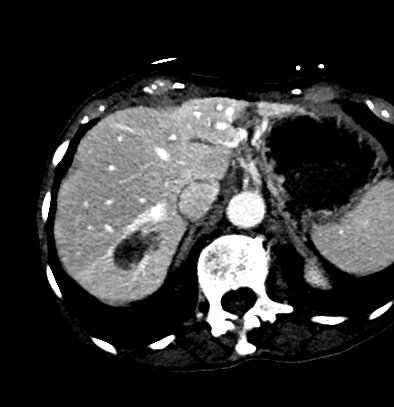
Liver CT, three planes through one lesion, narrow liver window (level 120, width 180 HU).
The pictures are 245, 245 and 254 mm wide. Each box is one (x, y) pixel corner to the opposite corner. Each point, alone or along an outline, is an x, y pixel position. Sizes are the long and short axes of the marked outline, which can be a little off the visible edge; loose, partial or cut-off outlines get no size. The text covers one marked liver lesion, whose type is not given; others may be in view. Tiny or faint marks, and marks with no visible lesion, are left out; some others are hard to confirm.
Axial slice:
This slice shows an ovoid hypoattenuating lesion in the right lobe, about 32 x 18 mm. It measures about 60 HU against about 145 HU in the liver around it. Its attenuation is heterogeneous, from about 35 to 95 HU. Position: (113, 232) to (158, 268).
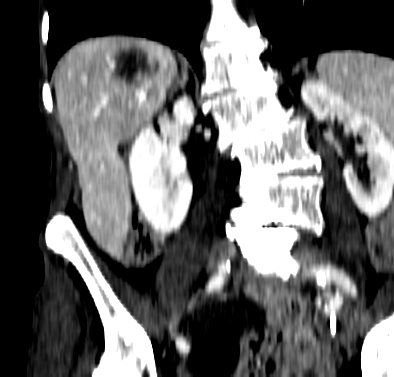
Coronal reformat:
28 x 21 mm. Its bounding box is (114, 48) to (157, 79).
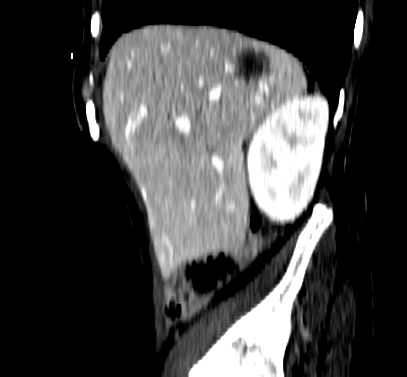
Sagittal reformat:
24 x 21 mm. Location on the image: (235, 48) to (268, 79).
Impression: The lesion spans 29 mm transverse, 23 mm anteroposterior and 20 mm craniocaudal, volume about 6.2 mL.